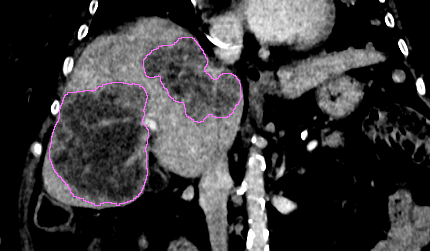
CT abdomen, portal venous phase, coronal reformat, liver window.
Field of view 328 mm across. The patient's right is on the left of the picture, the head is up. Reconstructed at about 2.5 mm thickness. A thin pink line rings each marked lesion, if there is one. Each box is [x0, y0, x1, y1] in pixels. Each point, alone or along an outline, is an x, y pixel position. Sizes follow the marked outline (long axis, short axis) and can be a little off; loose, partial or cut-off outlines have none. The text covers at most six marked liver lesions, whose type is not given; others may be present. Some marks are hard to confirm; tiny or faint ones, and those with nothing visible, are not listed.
Description: One marked liver lesion appears as two separate parts on this plane. (1a) 97 x 80 mm hypoattenuating part in the right hepatic lobe, at (98, 146). (1b) Hypoattenuating part in the liver, 79 x 46 mm overall, at (181, 66). Part 1a's attenuation is about 50 HU; the adjacent liver is about 110 HU. It enhances only in part, measuring from about 25 to 85 HU.